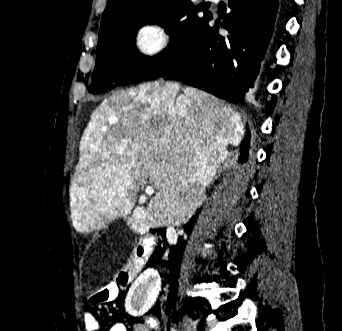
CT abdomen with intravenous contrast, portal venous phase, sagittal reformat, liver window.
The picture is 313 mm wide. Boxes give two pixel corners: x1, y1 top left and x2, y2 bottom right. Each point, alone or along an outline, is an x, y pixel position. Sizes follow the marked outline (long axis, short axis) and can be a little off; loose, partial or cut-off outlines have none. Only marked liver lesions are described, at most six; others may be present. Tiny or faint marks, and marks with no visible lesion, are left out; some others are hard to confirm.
Description: Large hypoattenuating lesion in the liver. It measures about 110 HU against about 130 HU in the liver around it. It shows heterogeneous contrast enhancement, from about 90 to 150 HU. Its outline is notched, as when neighboring lesions touch. Location on the image: (127, 120).
Impression: Large hypoattenuating lesion in the liver.